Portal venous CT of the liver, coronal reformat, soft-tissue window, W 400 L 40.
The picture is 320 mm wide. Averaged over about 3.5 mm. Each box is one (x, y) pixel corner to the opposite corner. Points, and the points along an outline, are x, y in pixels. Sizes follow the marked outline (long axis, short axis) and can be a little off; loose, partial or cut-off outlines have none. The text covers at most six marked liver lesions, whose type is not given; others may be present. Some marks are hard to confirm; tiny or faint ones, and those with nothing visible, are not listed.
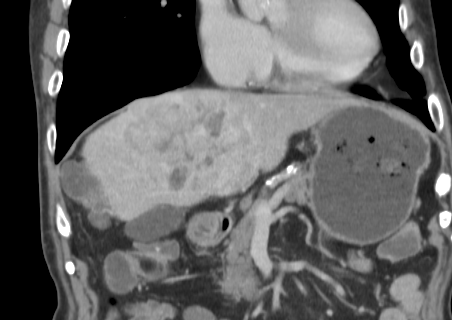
Description: Large lobulated lesion with heterogeneous enhancement in the liver. Its values run from about 55 to 120 HU. It may consist of adjoining lesions. Position: (188, 132).
Conclusion: Large lobulated lesion with heterogeneous enhancement in the liver on this plane.